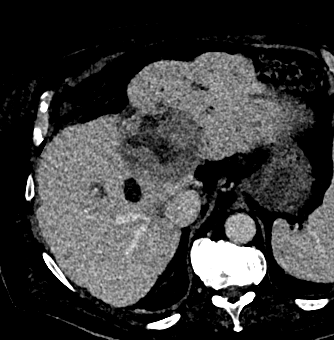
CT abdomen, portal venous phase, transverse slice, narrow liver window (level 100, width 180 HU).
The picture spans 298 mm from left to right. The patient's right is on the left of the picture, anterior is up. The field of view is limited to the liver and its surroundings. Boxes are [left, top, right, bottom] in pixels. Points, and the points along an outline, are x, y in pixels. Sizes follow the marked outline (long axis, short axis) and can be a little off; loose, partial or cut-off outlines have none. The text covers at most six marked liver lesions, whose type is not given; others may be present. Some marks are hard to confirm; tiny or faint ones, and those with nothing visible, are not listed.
- Findings: This slice shows two marked liver lesions. (1) Hypoattenuating mass, 80 by 72 mm, in the liver, outline 160,102 188,111 202,127 204,140 202,157 193,170 180,181 176,183 168,183 162,186 154,184 140,173 130,168 122,158 119,151 122,136 120,123 122,119 149,113. (2) 21 by 15 mm oval hypoattenuating lesion in the right lobe, outline 128,179 135,180 140,188 141,194 139,199 136,201 131,201 126,198 124,188 125,182.
- Appearance: Lesion 1 measures about 65 HU against about 100 HU in the liver around it. It is partially enhancing, ranging from about 30 to 90 HU.
- Impression: Multiple liver lesions in both lobes, up to 8.0 cm here.